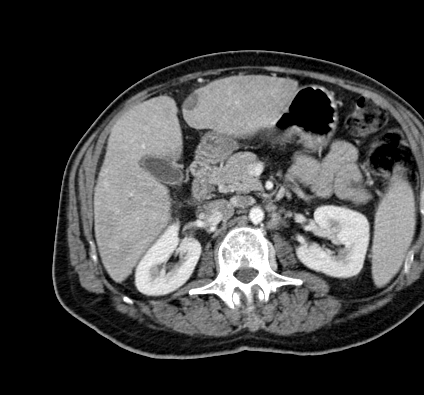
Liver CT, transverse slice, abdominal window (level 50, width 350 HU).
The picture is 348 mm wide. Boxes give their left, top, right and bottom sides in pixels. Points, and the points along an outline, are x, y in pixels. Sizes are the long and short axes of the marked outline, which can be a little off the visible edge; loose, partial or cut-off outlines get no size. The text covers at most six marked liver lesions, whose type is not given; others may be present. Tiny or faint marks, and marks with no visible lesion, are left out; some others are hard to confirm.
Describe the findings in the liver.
A hypoattenuating lesion is seen in the liver; it measures about 14 x 11 mm on this slice.
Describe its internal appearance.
Its attenuation is about 50 HU; the adjacent liver is about 105 HU. Its margin is well defined.
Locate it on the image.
Outline: (193, 94) (196, 95) (197, 97) (196, 106) (192, 109) (186, 109) (183, 106) (183, 103) (188, 96).